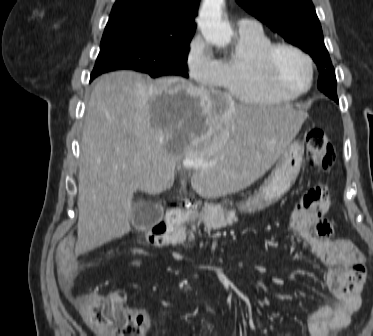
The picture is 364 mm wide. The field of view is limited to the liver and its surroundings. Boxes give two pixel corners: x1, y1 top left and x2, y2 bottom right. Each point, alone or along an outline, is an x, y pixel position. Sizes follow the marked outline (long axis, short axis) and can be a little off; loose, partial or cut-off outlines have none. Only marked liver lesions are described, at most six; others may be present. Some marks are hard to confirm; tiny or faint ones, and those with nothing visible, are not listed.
CT abdomen, coronal reformat, soft-tissue window, W 400 L 50.
Description: This plane shows a large hypoattenuating mass mostly in the left hepatic lobe. It measures about 45 HU against about 85 HU in the liver around it. It is heterogeneous, ranging from about 20 to 100 HU. Position: (187, 121).
IMPRESSION: Large hypoattenuating mass mostly in the left hepatic lobe on this plane.